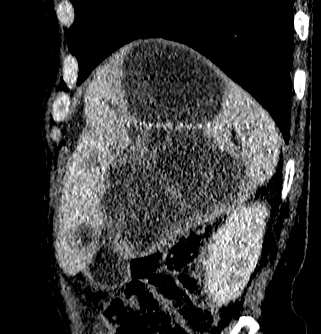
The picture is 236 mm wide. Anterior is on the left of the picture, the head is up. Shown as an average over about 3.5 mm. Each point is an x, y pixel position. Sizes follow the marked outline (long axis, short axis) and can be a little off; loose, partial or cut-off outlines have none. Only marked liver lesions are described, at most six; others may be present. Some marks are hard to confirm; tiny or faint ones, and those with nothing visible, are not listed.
Abdominal CT, sagittal reformatted image, narrow liver window (level 70, width 150 HU).
FINDINGS: Three focal liver lesions are marked on this plane. (1) Large lobulated hypoattenuating mass lesion, in the right liver lobe, abutting the liver capsule, at (168, 177). (2) 20 by 17 mm hypoattenuating focal lesion in the right hepatic lobe, anteriorly, at (85, 236). (3) Hypoattenuating focal lesion in the right liver lobe, toward the front, at (92, 160). This plane passes near its edge. Lesion 1 measures about 30 HU against about 80 HU in the liver around it. It could be a cluster of lesions or two adjacent lesions that have merged.
Impression: Three liver lesions in the right lobe on this plane. All are hypoattenuating to the liver.